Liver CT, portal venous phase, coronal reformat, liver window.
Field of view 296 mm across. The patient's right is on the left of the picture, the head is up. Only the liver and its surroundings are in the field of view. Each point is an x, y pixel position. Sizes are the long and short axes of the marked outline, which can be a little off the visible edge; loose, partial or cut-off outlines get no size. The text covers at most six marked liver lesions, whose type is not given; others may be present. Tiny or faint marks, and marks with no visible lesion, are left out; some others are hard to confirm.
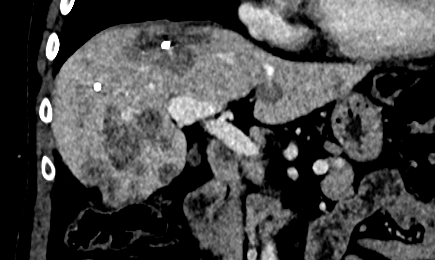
{"findings": "This plane shows six marked areas, which belong to four liver lesions. (1a) Large hypoattenuating part, in the right hepatic lobe, subcapsular, at (117, 162). (2) 5.9 x 3.7 cm hypoattenuating lesion in the liver, subcapsular, at (175, 46). (3) Hypoattenuating lesion, 1.8 x 1.7 cm, in the liver, at (270, 92). (1b) 1.5 x 1.2 cm hypoattenuating part in the right hepatic lobe, subcapsular, at (167, 171). (1c) Hypoattenuating part in the right liver lobe, at (85, 110). (4) Hypoattenuating focal lesion in the left lobe, at (338, 83).", "appearance": "Part 1a is hypoattenuating to the liver parenchyma by about 30 HU (80 versus 110 HU). It enhances unevenly, from about 50 to 115 HU. It could be a cluster of lesions or two adjacent lesions that have merged.", "impression": "Multiple liver lesions in both lobes. All are hypoattenuating to the liver."}